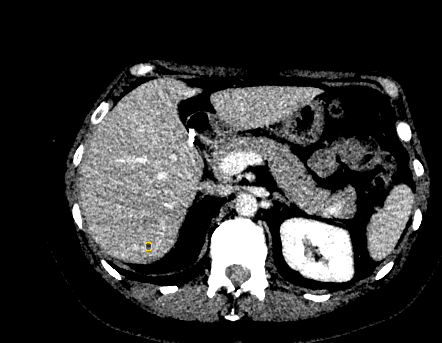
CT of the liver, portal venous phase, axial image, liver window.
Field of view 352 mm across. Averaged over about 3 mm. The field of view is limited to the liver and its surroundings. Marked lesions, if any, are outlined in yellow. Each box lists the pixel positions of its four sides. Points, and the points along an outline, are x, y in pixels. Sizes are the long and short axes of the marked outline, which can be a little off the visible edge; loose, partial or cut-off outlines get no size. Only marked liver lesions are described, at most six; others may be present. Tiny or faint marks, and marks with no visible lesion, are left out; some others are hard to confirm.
On this image: Hypoattenuating lesion in the right lobe, toward the back, about 6 by 4 mm. It is too small to characterize.
IMPRESSION: Hypoattenuating lesion, 6 mm, in the right lobe.